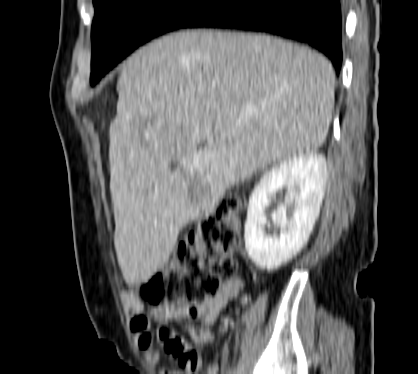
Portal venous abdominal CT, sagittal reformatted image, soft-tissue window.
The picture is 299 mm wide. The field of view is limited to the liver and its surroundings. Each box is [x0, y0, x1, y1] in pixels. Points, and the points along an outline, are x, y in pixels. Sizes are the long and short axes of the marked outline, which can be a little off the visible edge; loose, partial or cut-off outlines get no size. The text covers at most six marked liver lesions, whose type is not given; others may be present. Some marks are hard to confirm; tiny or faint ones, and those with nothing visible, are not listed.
On this image: There is a hypoattenuating focal lesion mostly in the right hepatic lobe. It is hypoattenuating to the liver parenchyma by about 30 HU (80 versus 110 HU). It shows heterogeneous contrast enhancement, from about 50 to 105 HU. Location on the image: (195, 192).
IMPRESSION: Hypoattenuating focal lesion mostly in the right hepatic lobe on this plane.